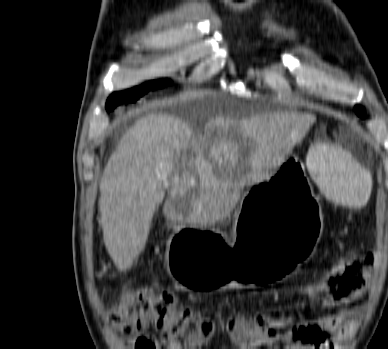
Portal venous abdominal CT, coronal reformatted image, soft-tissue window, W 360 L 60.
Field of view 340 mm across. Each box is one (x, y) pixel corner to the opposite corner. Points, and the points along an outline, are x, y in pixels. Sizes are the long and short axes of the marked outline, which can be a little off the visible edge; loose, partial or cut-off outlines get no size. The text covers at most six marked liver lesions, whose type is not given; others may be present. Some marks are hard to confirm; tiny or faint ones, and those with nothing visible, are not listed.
One marked liver lesion appears as two separate parts on this plane. (1a) Hypoattenuating part, 5.8 x 4.9 cm, in the left liver lobe, outline 234,120 242,123 246,136 252,137 257,143 257,150 251,154 250,173 247,179 238,185 229,185 228,182 221,182 214,176 210,163 203,156 202,143 204,134 211,126 223,126 224,123 233,123. (1b) 6.2 x 2.6 cm hypoattenuating part mainly in the left lobe, outline 185,146 190,146 196,154 195,182 198,189 198,196 193,200 188,216 174,213 169,208 171,191 168,177 172,170 172,160 175,154 180,149 184,149. Part 1a measures about 45 HU against about 80 HU in the liver around it. It is partially enhancing, ranging from about 20 to 85 HU.